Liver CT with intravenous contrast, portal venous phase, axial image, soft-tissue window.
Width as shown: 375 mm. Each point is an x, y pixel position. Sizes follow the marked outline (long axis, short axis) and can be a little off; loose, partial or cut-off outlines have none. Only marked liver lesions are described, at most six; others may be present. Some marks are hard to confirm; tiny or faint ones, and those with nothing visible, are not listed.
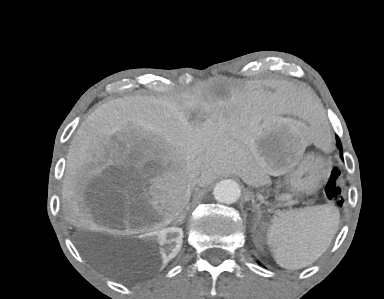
On this image: Four focal liver lesions are marked on this slice. (1) Rounded hypoattenuating lesion, 117 by 103 mm, mainly in the right lobe, at (134, 178). (2) Round hypoattenuating mass lesion, 48 by 46 mm, in the left hepatic lobe, at (280, 148). (3) Oval hypoattenuating, poorly enhancing lesion, in the left liver lobe, at (218, 89). It is larger on the slices below. (4) Hypoattenuating focal lesion in the left lobe, at (196, 116). Lesion 1's attenuation is about 50 HU; the adjacent liver is about 95 HU. It is partially enhancing, ranging from about 15 to 90 HU.
IMPRESSION: Four liver lesions in both lobes, the largest 11.7 cm on this slice. All are hypoattenuating to the liver.